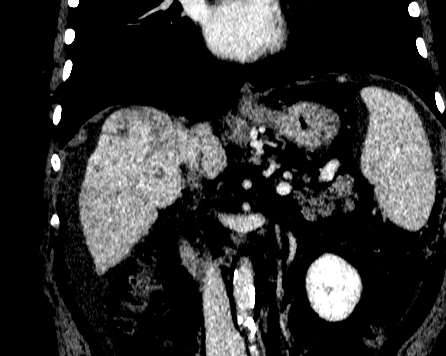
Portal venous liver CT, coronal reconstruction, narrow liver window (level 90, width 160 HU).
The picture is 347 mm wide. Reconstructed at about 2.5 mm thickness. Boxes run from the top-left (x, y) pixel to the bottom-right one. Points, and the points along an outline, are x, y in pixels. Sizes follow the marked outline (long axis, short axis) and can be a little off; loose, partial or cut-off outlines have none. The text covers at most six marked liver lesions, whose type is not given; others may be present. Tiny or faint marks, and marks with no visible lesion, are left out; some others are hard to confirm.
{"findings": "There is a heterogeneously enhancing lesion mainly in the right lobe.", "appearance": "Its values run from about 70 to 135 HU.", "position": "(148, 130).", "impression": "Heterogeneously enhancing lesion mainly in the right lobe on this plane."}